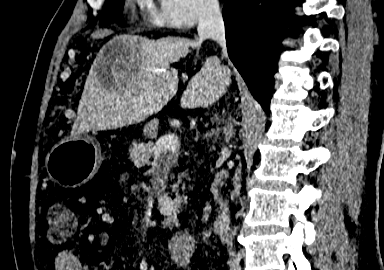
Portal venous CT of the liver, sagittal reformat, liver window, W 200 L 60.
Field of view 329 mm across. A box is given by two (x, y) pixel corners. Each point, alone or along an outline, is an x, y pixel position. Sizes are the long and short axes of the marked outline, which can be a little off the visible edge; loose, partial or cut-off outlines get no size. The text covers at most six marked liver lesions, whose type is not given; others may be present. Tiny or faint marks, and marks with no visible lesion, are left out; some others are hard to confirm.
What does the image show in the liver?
A hypoattenuating, poorly enhancing mass lesion is seen in the left liver lobe, abutting the liver capsule; it measures about 51 by 40 mm on this plane.
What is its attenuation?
It measures about 45 HU against about 80 HU in the liver around it.
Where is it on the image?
Its outline runs through (119, 37) (130, 37) (131, 39) (139, 41) (142, 50) (141, 64) (137, 80) (131, 87) (123, 91) (120, 90) (110, 91) (106, 90) (101, 86) (96, 76) (94, 67) (98, 56) (106, 44) (112, 40) (118, 39).